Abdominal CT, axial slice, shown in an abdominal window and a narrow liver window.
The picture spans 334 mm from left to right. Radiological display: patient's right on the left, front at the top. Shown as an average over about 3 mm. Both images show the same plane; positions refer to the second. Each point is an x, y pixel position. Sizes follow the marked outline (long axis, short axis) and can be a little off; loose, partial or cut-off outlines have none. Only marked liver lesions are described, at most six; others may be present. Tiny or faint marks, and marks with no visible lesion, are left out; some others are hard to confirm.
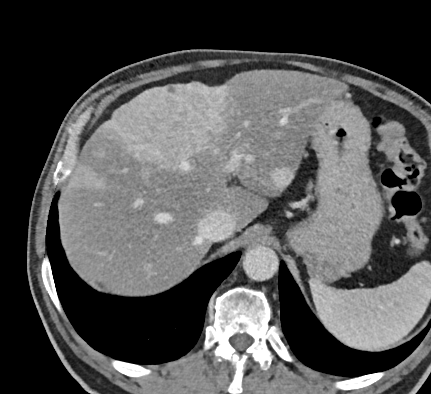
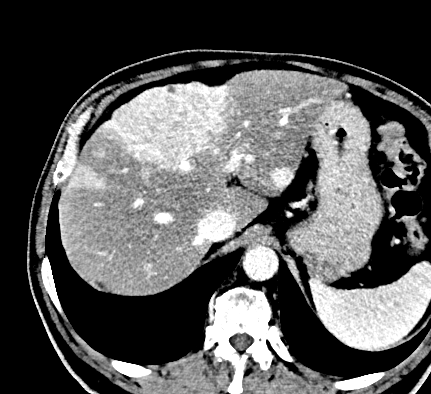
Findings: At least three marked liver lesions are seen on this slice. (1) Lesion in the liver, at (163, 130). (2) Rounded hyperattenuating focal lesion, 17 by 16 mm, in the left hepatic lobe, subcapsular, at (281, 177). (3) 7 mm lesion in the left lobe, abutting the liver capsule, at (171, 89). At this size, lesion 3 is too small to characterize.
Summary: Multiple liver lesions.